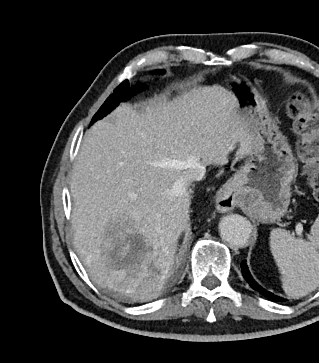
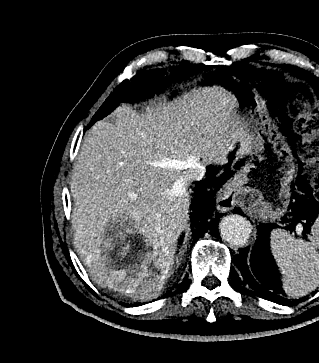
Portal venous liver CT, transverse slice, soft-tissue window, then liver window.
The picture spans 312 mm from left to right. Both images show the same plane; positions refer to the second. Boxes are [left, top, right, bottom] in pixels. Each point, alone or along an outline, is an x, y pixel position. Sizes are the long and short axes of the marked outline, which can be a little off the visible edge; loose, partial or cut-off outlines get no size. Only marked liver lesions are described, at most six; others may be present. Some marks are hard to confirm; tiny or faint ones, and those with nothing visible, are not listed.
Description: A large hypoattenuating mass is seen in the right hepatic lobe. It measures about 75 HU against about 100 HU in the liver around it. It enhances only in part, measuring from about 35 to 105 HU. Position: (136, 263).
Impression: Large hypoattenuating mass in the right hepatic lobe on this slice.